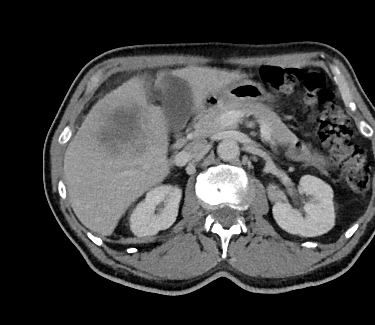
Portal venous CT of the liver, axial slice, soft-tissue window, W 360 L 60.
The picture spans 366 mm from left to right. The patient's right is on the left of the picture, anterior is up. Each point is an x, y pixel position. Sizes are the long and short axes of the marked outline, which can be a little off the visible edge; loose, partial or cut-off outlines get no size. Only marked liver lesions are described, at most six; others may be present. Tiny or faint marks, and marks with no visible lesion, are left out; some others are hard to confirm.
This slice shows a large hypoattenuating, poorly enhancing mass lesion in the right hepatic lobe. This slice passes near its lower end. It is hypoattenuating to the liver parenchyma by about 35 HU (50 versus 85 HU). Location on the image: (122, 132).